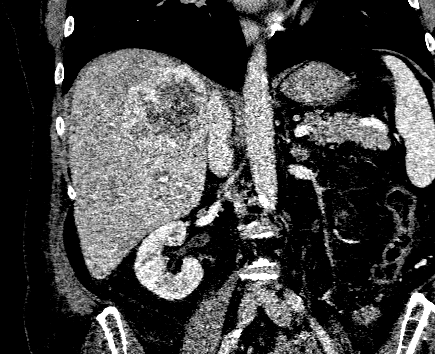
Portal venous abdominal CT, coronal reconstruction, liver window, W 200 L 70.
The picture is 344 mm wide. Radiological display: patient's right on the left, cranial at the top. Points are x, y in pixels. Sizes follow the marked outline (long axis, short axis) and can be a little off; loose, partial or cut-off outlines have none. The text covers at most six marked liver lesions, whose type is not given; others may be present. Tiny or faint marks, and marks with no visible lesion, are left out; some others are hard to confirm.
- Findings: Lobulated mass with heterogeneous contrast enhancement mainly in the right lobe, about 71 x 65 mm overall.
- Appearance: It enhances only in part, measuring from about 20 to 135 HU. Its outline is notched, as when neighboring lesions touch.
- Impression: Lobulated mass with heterogeneous contrast enhancement, 7.1 cm, mainly in the right lobe.